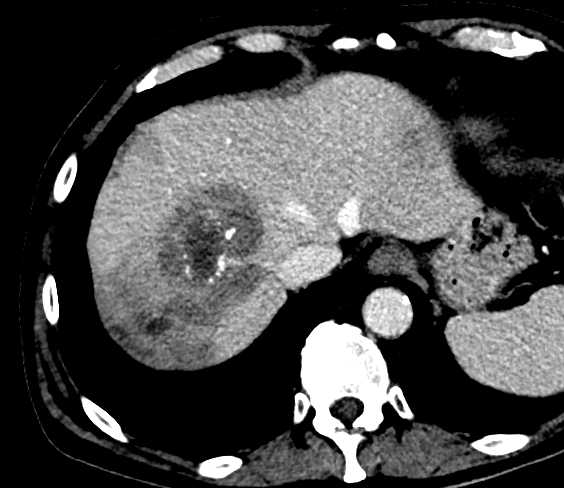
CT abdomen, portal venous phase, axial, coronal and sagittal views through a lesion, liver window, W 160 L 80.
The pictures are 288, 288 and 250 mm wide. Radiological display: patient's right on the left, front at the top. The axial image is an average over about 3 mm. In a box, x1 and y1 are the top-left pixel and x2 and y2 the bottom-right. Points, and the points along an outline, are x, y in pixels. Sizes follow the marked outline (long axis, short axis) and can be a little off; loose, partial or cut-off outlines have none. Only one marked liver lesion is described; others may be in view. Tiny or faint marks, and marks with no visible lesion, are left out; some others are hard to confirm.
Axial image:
Large hypoattenuating lesion mainly in the right lobe. Its attenuation is about 65 HU; the adjacent liver is about 100 HU. It enhances only in part, measuring from about 35 to 90 HU. It could be a cluster of lesions or two adjacent lesions that have merged. It lies at (206, 254).
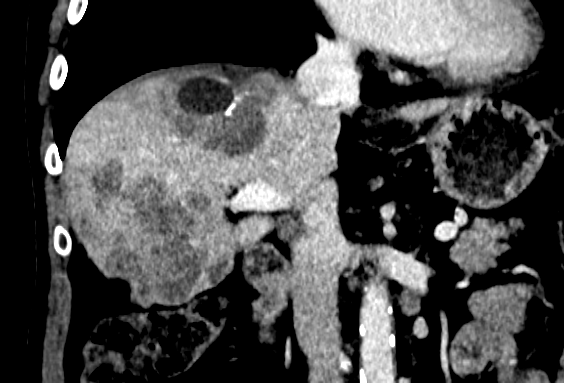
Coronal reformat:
Position: (223, 106).
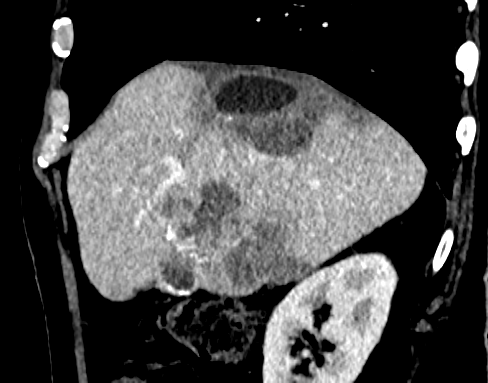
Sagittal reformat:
92 x 45 mm. Position: x1=191 y1=63 x2=370 y2=157.
Conclusion: Large hypoattenuating lesion mainly in the right lobe.